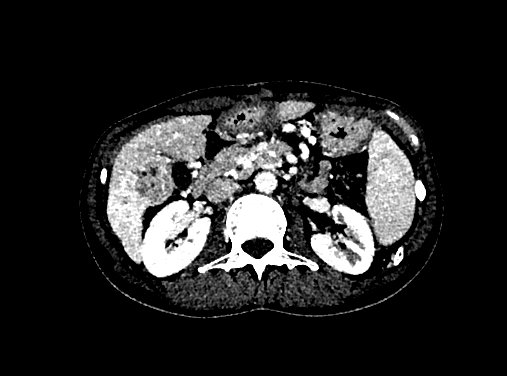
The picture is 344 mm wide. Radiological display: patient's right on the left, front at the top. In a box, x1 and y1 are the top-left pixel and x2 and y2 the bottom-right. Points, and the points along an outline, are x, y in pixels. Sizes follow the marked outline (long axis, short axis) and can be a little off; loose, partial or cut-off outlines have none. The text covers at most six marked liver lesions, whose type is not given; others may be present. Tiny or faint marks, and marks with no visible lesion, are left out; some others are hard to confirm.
CT abdomen, transverse slice, liver window.
- Findings: This slice shows a hypoattenuating focal lesion in the right hepatic lobe.
- Appearance: It measures about 125 HU against about 155 HU in the liver around it.
- Position: It lies at (151, 188).
- Impression: Hypoattenuating focal lesion in the right hepatic lobe on this slice.